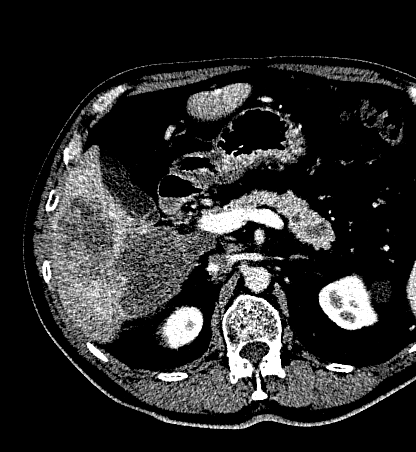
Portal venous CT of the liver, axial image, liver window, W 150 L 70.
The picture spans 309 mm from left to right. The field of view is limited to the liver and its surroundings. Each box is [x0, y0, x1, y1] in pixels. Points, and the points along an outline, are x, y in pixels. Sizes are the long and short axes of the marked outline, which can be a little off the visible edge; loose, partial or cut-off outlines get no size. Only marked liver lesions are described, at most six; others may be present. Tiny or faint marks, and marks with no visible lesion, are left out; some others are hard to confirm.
{"findings": "One marked liver lesion appears as two separate parts on this slice. (1a) Large hypoattenuating, poorly enhancing part, mainly in the right lobe, subcapsular, at (154, 263). (1b) 51 x 40 mm hypoattenuating part in the right liver lobe, outline 75,198 81,198 85,201 97,203 113,221 113,247 103,258 89,265 80,265 67,257 63,248 64,236 58,226 58,219 71,200.", "appearance": "Part 1a is hypoattenuating to the liver parenchyma by about 35 HU (45 versus 80 HU)."}